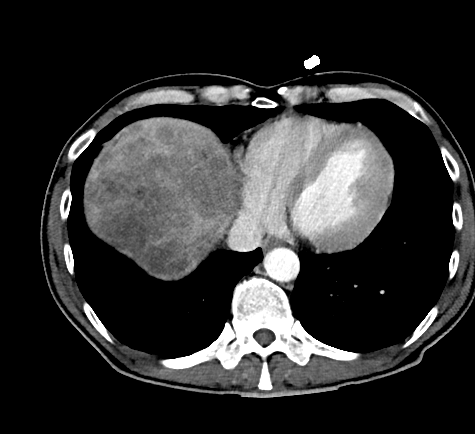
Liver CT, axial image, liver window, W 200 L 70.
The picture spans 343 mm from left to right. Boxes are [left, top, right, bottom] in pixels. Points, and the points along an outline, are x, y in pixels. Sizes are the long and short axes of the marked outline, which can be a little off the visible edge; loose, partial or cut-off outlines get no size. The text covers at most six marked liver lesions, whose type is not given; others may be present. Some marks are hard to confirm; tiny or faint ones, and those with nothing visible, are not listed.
A large hypoattenuating lesion is seen in the liver, subcapsular. Its attenuation is about 60 HU; the adjacent liver is about 90 HU. Position: (146, 199).